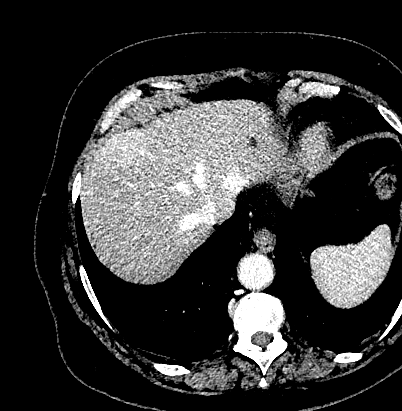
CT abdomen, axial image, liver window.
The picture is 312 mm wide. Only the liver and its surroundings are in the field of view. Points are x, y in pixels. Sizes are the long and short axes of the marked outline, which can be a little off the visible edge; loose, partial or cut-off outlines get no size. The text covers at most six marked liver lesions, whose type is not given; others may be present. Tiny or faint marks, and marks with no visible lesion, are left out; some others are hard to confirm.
Description: There is a hypoattenuating focal lesion in the left lobe, measuring about 0.7 cm. It is too small to characterize. Position: (253, 143).
Conclusion: Hypoattenuating focal lesion in the left lobe, up to 7 mm here.